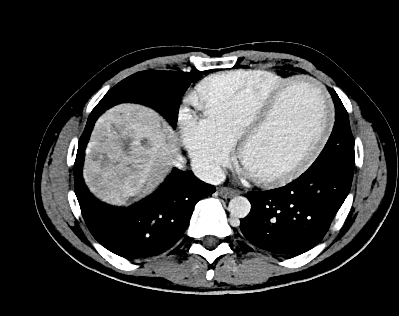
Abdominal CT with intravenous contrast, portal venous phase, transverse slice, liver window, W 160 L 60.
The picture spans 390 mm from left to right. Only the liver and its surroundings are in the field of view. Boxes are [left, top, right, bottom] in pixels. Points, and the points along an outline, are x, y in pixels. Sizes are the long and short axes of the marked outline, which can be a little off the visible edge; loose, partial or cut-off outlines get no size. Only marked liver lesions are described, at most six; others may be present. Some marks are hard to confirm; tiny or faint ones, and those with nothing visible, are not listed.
{"findings": "There is an ovoid mass mostly in the right hepatic lobe, subcapsular, measuring about 98 x 63 mm.", "position": "Its outline runs through 123,106 141,106 149,111 153,115 158,124 159,139 157,146 143,172 141,180 138,185 132,190 124,192 118,197 107,199 99,196 92,189 88,177 88,161 90,156 93,134 96,126 109,112.", "impression": "Ovoid mass mostly in the right hepatic lobe, up to 9.8 cm here."}